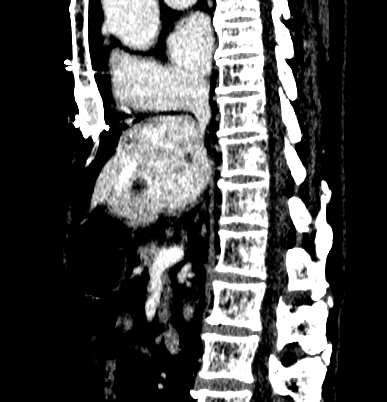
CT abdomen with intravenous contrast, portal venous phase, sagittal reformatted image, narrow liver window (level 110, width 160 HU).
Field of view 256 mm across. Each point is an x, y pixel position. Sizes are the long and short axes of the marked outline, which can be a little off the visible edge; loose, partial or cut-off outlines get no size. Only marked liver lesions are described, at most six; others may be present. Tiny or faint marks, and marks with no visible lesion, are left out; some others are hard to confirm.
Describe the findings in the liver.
This plane shows a large hyperattenuating mass lesion in the liver.
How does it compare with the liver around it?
Its attenuation is about 150 HU; the adjacent liver is about 130 HU. It enhances unevenly, from about 115 to 180 HU.
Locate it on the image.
It lies at (167, 162).